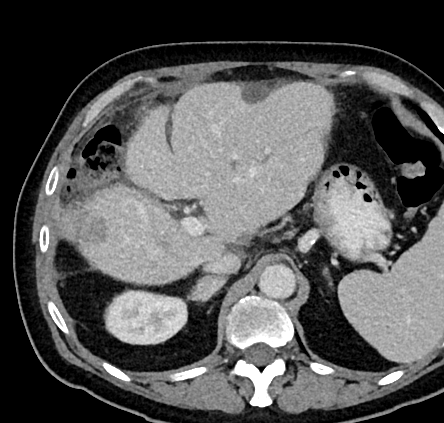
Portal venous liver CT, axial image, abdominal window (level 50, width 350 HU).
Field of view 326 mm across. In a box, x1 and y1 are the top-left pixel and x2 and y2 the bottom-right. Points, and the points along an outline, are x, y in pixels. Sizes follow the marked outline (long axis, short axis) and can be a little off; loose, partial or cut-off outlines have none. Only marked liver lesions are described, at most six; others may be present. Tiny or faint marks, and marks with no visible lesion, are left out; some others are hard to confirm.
Findings: At least two marked liver lesions are seen on this slice. (1) Rounded hypoattenuating focal lesion in the right lobe, at (88, 229). This slice passes near its lower end. (2) 2.1 x 1.6 cm hypoattenuating lesion in the left hepatic lobe, abutting the liver capsule, within x1=242 y1=82 x2=268 y2=103. Lesion 1 is hypoattenuating to the liver parenchyma by about 35 HU (70 versus 105 HU).
Conclusion: Multiple liver lesions in both lobes.